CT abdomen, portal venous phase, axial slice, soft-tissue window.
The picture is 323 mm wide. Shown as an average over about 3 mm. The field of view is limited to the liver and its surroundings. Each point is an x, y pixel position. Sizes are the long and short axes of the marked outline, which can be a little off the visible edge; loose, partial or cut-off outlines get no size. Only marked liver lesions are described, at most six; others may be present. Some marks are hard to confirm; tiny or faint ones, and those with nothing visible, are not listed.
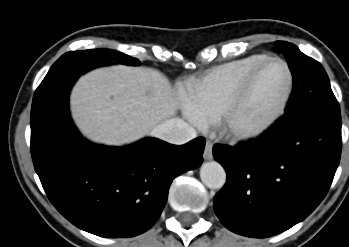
Two focal liver lesions are marked on this slice. (1) 0.7 cm hypoattenuating lesion in the liver, at (148, 92). (2) Hypoattenuating lesion, 0.4 cm, in the liver, at (112, 97). Both are too small to characterize.